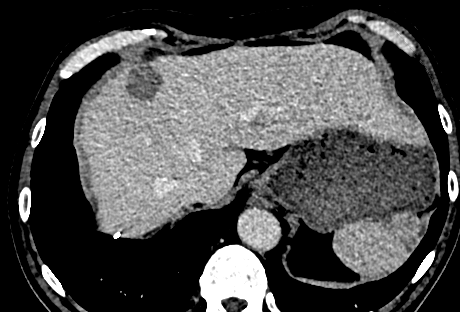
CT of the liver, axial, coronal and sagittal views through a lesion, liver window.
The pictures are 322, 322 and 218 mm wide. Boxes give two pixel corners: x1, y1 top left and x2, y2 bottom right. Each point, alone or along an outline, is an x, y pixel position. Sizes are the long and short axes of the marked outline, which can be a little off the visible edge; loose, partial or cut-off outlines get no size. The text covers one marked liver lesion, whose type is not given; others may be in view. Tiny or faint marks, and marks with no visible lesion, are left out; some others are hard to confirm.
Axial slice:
There is a round hypoattenuating focal lesion in the liver, measuring about 27 x 26 mm. Its attenuation is about 60 HU; the adjacent liver is about 100 HU. Its bounding box is x1=125 y1=64 x2=162 y2=100.
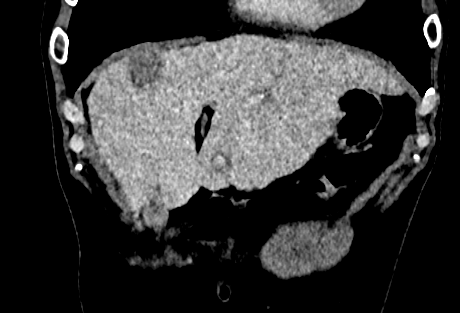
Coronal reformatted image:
32 x 26 mm. It lies within x1=126 y1=46 x2=162 y2=91.
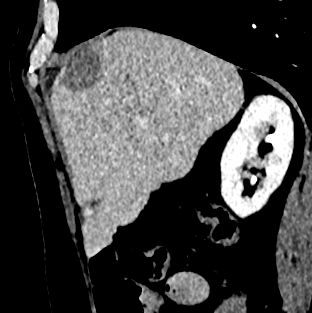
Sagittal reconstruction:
34 x 25 mm. It lies within x1=62 y1=46 x2=100 y2=91.
IMPRESSION: The lesion spans 27 mm transverse, 29 mm anteroposterior and 32 mm craniocaudal, volume about 12 mL.